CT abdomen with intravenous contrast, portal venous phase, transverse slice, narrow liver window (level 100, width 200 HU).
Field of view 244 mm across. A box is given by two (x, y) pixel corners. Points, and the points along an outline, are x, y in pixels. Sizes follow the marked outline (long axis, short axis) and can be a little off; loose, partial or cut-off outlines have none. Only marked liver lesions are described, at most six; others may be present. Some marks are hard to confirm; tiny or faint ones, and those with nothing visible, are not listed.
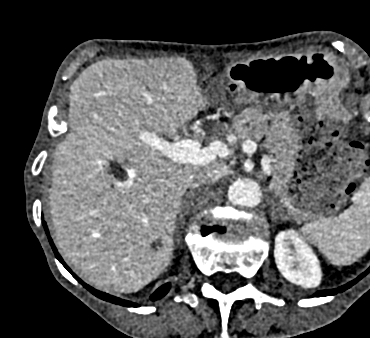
Two marked liver lesions are seen on this slice. (1) Hypoattenuating lesion in the right lobe, at (117, 169). (2) 7 mm hypoattenuating lesion in the right liver lobe, toward the back, within (152, 240)-(161, 249). Lesion 2 is too small to characterize. Lesion 1 is hypoattenuating to the liver parenchyma by about 80 HU (40 versus 120 HU). Its margin is well defined.